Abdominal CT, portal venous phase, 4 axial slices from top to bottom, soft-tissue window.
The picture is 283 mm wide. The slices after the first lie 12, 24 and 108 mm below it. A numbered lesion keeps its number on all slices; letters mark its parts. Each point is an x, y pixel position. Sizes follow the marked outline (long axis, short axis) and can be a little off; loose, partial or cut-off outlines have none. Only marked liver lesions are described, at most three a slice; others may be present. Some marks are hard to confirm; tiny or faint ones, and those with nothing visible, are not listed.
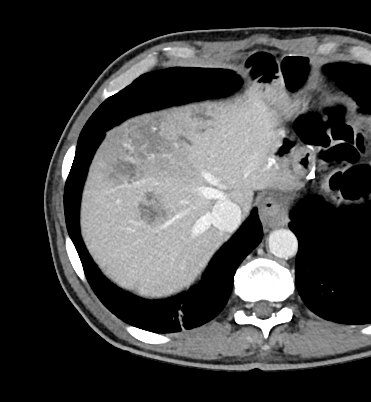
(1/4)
Three focal liver lesions are marked on this slice. (1) 63 by 42 mm ovoid hypoattenuating lesion mostly in the right hepatic lobe, at (145, 145). (2) Hypoattenuating lesion, 24 by 20 mm, in the right lobe, at (151, 211). (3) Hypoattenuating focal lesion, in the liver, at (200, 113). Lesion 1's attenuation is about 85 HU; the adjacent liver is about 110 HU. It enhances unevenly, from about 55 to 115 HU.
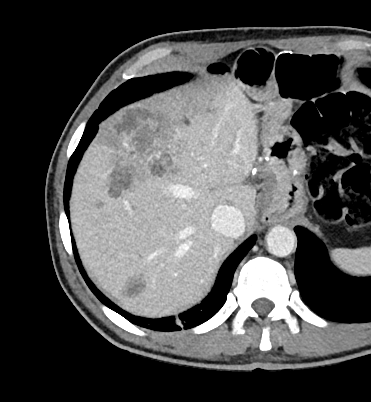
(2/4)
Three marked liver lesions are seen on this slice. (1) 76 by 57 mm hypoattenuating lesion mostly in the right hepatic lobe, at (143, 137). (4) Hypoattenuating lesion, 19 by 15 mm, in the right lobe, posteriorly, at (135, 285). (5) Hypoattenuating lesion, 6 mm, in the right liver lobe, at (99, 204). Lesion 5 is too small to characterize. Lesion 1 is hypoattenuating to the liver parenchyma by about 45 HU (75 versus 120 HU). It enhances unevenly, from about 40 to 115 HU.
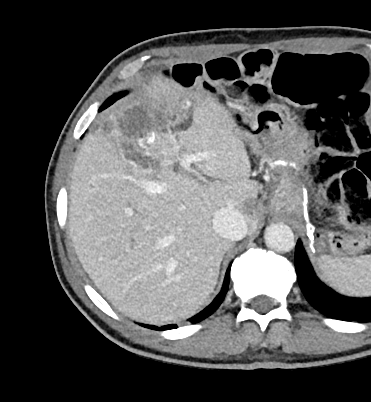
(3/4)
Two marked liver lesions are seen on this slice. (1) Large lobulated hypoattenuating lesion mainly in the right lobe, at (141, 133). (6) Hypoattenuating focal lesion, 8 mm, in the liver, at (249, 205). Lesion 1 is hypoattenuating to the liver parenchyma by about 45 HU (70 versus 115 HU). It is partially enhancing, ranging from about 35 to 135 HU.
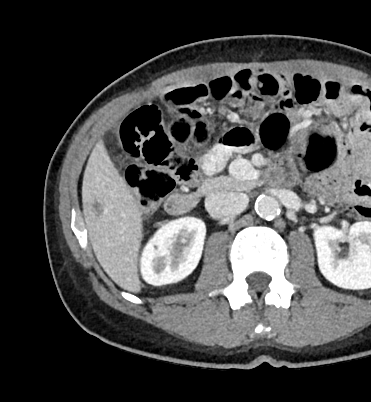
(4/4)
(7) A hypoattenuating, poorly enhancing lesion is seen in the right hepatic lobe; it measures about 11 by 9 mm on this slice. Its attenuation is about 60 HU; the adjacent liver is about 120 HU. Its margin is well defined. Location on the image: (97, 207).
Summary: These slices show seven marked liver lesions.